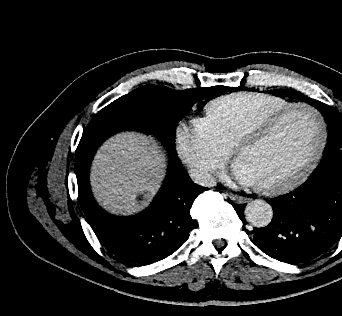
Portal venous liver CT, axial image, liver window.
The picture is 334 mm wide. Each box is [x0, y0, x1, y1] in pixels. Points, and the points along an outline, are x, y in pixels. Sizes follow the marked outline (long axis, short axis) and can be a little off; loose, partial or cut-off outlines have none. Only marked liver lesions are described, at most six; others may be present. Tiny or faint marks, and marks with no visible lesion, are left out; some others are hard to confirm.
Description: There is a poorly enhancing, hypoattenuating lesion in the right liver lobe, subcapsular, measuring about 15 x 13 mm. Its attenuation is about 50 HU; the adjacent liver is about 80 HU. Position: [136, 192, 150, 204].
Impression: Poorly enhancing, hypoattenuating lesion in the right liver lobe, 1.5 cm on this slice.